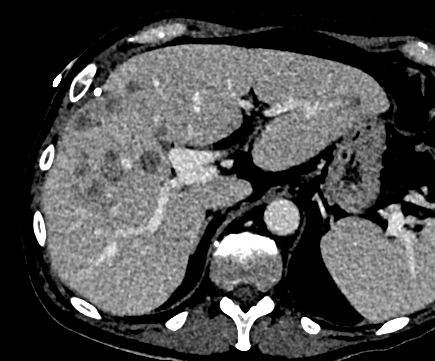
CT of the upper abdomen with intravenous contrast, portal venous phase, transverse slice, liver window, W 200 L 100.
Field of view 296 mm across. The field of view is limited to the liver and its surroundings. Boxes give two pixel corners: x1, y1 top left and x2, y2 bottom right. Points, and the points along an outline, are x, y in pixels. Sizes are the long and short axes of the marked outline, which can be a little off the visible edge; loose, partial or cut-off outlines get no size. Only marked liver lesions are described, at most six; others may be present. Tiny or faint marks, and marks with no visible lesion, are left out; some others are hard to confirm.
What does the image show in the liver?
There are seven marked areas on this slice; they are parts of four liver lesions. (1a) Lobulated hypoattenuating part, in the right lobe, at (91, 184). It is larger on the slices below. (1b) Round hypoattenuating part in the right lobe, at (149, 161). This slice passes near its upper end. (2a) Hypoattenuating part, 14 x 11 mm, in the right liver lobe, toward the front, outline 81,114 85,114 92,119 93,124 90,127 86,129 76,128 74,121. (3) Hypoattenuating lesion, 11 x 9 mm, in the left lobe, outline 352,96 360,99 360,104 355,108 351,108 346,105 346,98. (4) Hypoattenuating lesion in the liver, at (132, 86). It is larger on the slices below. (2b) 8 x 6 mm hypoattenuating part in the right liver lobe, anteriorly, outline 109,101 114,103 114,109 112,112 109,112 106,109 106,105.
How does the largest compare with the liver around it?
Part 1a's attenuation is about 90 HU; the adjacent liver is about 110 HU. It may consist of adjoining lesions.